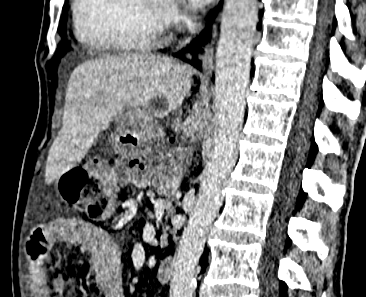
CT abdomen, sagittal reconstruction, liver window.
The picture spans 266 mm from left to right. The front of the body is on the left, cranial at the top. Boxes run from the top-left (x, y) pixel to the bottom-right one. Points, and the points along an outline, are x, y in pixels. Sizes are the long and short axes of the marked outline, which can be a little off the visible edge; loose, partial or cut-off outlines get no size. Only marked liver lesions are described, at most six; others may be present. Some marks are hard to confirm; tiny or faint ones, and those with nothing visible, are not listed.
On this image: This plane shows an ovoid hypoattenuating lesion in the left liver lobe, about 15 by 11 mm. It measures about 25 HU against about 70 HU in the liver around it. Position: (149, 96) to (167, 110).
Summary: Ovoid hypoattenuating lesion in the left liver lobe, up to 1.5 cm here.